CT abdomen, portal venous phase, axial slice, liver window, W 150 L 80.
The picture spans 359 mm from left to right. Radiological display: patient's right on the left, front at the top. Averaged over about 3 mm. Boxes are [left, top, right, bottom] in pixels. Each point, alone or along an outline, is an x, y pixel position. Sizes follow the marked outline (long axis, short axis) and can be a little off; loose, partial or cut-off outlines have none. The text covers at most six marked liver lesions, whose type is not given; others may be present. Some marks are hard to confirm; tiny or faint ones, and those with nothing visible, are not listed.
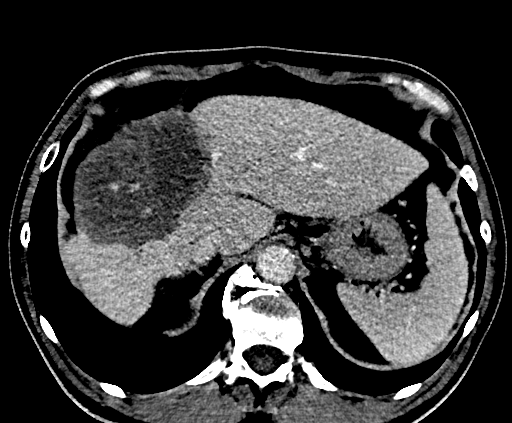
Findings: Oval poorly enhancing, hypoattenuating lesion mainly in the right lobe, about 11.0 x 7.9 cm. It measures about 40 HU against about 90 HU in the liver around it. Its edge follows 168,115 188,117 194,122 199,133 206,137 210,158 206,187 180,212 177,226 163,238 150,239 136,247 92,241 80,226 75,201 81,165 93,152 112,142 123,127 136,122 157,121.
IMPRESSION: Oval poorly enhancing, hypoattenuating lesion mainly in the right lobe, up to 11.0 cm here.